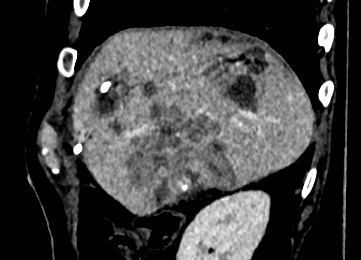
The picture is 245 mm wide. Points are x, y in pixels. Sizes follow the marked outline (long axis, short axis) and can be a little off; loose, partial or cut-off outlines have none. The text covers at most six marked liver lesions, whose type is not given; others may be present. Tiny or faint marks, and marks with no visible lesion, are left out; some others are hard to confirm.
Portal venous CT of the liver, sagittal reformat, liver window, W 200 L 100.
FINDINGS: There are six marked areas on this plane; they are parts of four liver lesions. (1a) Hypoattenuating part, 80 by 71 mm, in the right lobe, at (179, 157). (2a) Hypoattenuating part in the right lobe, toward the back, abutting the liver capsule, at (240, 87). (3) Oval hypoattenuating mass, 30 by 16 mm, in the right hepatic lobe, toward the front, at (106, 105). (1b) 13 by 12 mm poorly enhancing, hypoattenuating part in the right liver lobe, at (148, 88). (4) 12 by 11 mm round poorly enhancing, hypoattenuating lesion in the right liver lobe, toward the front, at (117, 127). (2b) Ovoid hypoattenuating part, 13 by 8 mm, in the right hepatic lobe, at (204, 36). Part 1a's attenuation is about 80 HU; the adjacent liver is about 110 HU. It shows heterogeneous contrast enhancement, from about 50 to 110 HU.
IMPRESSION: Multiple liver lesions in the right lobe. All are hypoattenuating to the liver.